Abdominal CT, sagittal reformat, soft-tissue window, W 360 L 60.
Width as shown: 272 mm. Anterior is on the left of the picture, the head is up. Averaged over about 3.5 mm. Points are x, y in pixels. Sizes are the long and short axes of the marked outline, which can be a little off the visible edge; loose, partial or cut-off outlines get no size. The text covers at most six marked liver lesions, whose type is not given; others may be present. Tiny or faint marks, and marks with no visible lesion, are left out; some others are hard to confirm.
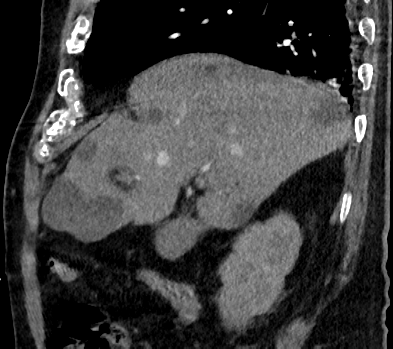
{"findings": "Five focal liver lesions are marked on this plane. (1) Hypoattenuating focal lesion, 56 by 36 mm, in the liver, at (65, 208). (2) Rounded hypoattenuating focal lesion, 25 by 23 mm, in the right liver lobe, posteriorly, at (328, 111). (3) Oval hypoattenuating lesion in the right hepatic lobe, at (243, 211). This plane passes near its edge. (4) 16 by 12 mm hypoattenuating lesion in the liver, subcapsular, at (86, 151). (5) Rounded hypoattenuating lesion, 12 by 11 mm, in the right lobe, at (154, 115).", "appearance": "Lesion 1's attenuation is about 15 HU; the adjacent liver is about 45 HU.", "impression": "Multiple liver lesions, up to 5.6 cm here. All are hypoattenuating to the liver."}